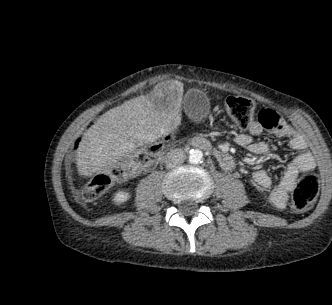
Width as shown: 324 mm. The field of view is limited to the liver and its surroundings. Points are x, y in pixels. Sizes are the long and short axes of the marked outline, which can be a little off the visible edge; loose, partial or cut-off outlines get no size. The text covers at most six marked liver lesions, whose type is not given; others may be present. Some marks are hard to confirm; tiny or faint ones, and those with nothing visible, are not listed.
Abdominal CT, axial image, soft-tissue window, W 350 L 50.
Findings: Round hypoattenuating lesion in the liver, about 34 by 29 mm. It measures about 50 HU against about 80 HU in the liver around it.
Conclusion: Round hypoattenuating lesion, 3.4 cm, in the liver.